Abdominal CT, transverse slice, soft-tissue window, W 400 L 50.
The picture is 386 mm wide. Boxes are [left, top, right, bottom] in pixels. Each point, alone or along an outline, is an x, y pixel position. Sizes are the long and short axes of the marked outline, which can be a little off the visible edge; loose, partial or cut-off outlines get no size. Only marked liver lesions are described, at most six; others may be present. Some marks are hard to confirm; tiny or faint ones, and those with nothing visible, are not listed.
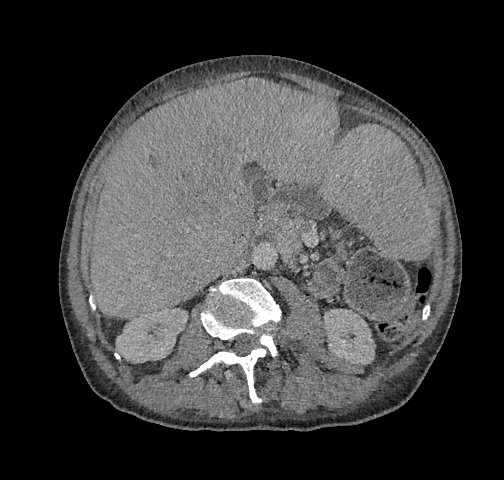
Description: A hypoattenuating lesion is seen in the liver. It lies at (155, 165).
Impression: Hypoattenuating lesion in the liver on this slice.